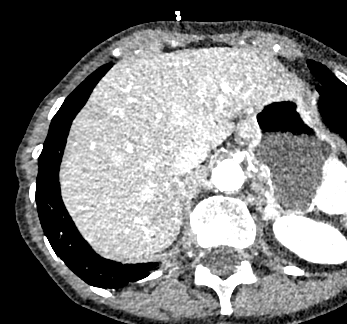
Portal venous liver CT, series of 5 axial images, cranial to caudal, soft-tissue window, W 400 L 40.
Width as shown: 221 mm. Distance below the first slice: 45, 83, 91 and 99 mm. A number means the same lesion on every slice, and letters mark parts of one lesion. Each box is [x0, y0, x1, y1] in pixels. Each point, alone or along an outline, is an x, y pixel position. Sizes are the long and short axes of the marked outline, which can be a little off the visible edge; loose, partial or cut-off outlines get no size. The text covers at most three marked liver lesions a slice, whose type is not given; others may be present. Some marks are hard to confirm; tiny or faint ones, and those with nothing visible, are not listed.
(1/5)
No marked lesion here. The liver measures about 170 HU.
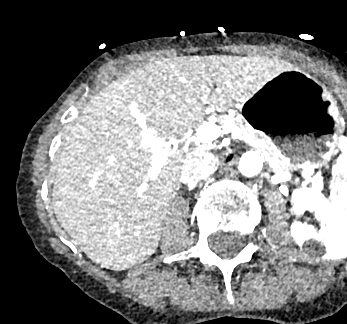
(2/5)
No focal liver lesion is marked on this slice. The liver measures about 170 HU.
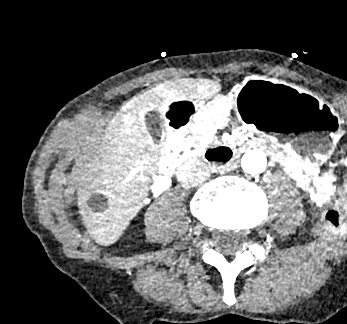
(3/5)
(1) This slice shows a hypoattenuating lesion in the right lobe. This slice passes near its upper end. Its attenuation is about 30 HU; the adjacent liver is about 160 HU. Its margin is well defined. Location on the image: (98, 203).
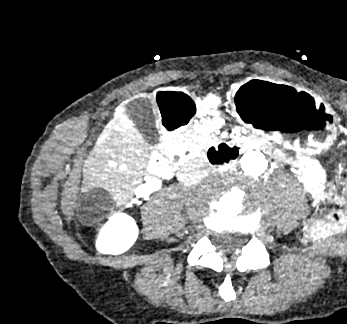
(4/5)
(1) Hypoattenuating focal lesion in the right hepatic lobe, subcapsular, about 26 by 22 mm. Its attenuation is about 15 HU; the adjacent liver is about 170 HU. Its attenuation is heterogeneous, from about -20 to 55 HU. Position: [77, 189, 111, 224].
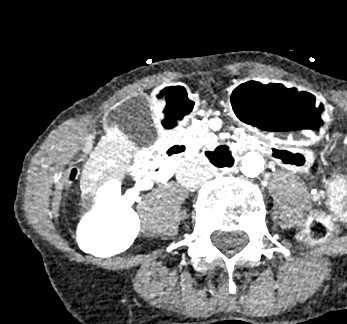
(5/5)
(1) This slice shows a focal lesion in the right liver lobe, abutting the liver capsule. This slice passes near its lower end. Location on the image: (89, 199).
Impression: One liver lesion is marked in the scan in the right lobe. It is 2.4 x 2.5 x 2.0 cm in extent (transverse x anteroposterior x craniocaudal), about 4.7 mL.